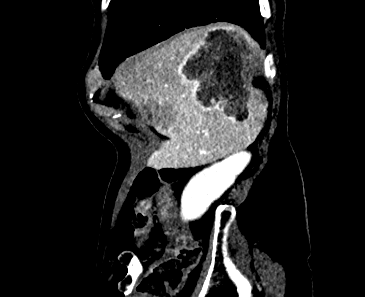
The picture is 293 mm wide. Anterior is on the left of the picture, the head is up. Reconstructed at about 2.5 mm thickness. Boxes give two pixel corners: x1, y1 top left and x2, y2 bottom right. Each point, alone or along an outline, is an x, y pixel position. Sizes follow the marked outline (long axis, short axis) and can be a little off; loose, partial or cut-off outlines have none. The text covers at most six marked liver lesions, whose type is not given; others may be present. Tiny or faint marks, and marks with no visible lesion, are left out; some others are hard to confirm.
CT of the liver, sagittal reformat, liver window, W 200 L 110.
FINDINGS: Two focal liver lesions are marked on this plane. (1) Hypoattenuating mass, 77 x 60 mm, in the right hepatic lobe, outline 221,28 232,29 246,36 254,48 253,59 258,68 250,77 250,97 247,104 247,116 243,120 236,120 225,114 223,109 219,106 203,106 197,99 195,82 187,77 183,71 183,67 188,59 205,41 209,33. (2) Ovoid hypoattenuating lesion in the right lobe, at (163, 116). This plane passes near its edge. Lesion 1 is hypoattenuating to the liver parenchyma by about 80 HU (50 versus 130 HU). It is heterogeneous, ranging from about 25 to 95 HU. It is well circumscribed.
Summary: Multiple liver lesions in the right lobe, up to 7.7 cm here.